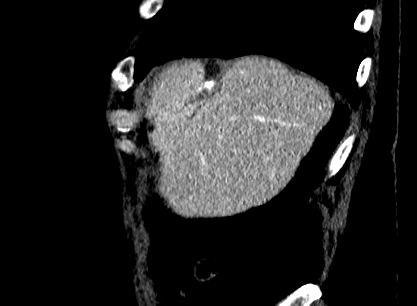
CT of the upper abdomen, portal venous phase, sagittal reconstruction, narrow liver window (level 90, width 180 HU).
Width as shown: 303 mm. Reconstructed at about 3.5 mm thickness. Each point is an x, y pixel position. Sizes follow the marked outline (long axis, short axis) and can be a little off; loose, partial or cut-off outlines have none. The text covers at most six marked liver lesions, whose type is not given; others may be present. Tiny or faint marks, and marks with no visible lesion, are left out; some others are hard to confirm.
On this image: A hypoattenuating mass is seen in the right hepatic lobe, abutting the liver capsule. It measures about 40 HU against about 110 HU in the liver around it. It may consist of adjoining lesions. A markedly hyperattenuating focus of over 300 HU lies within it. Position: (212, 69).
IMPRESSION: Hypoattenuating mass in the right hepatic lobe on this plane.